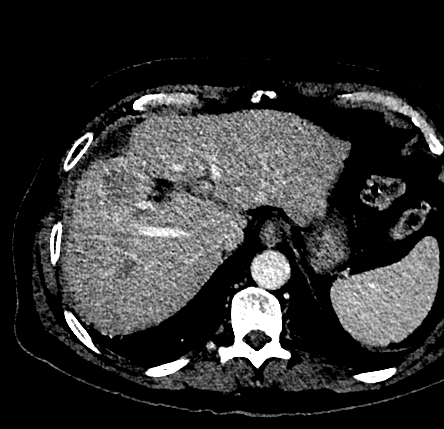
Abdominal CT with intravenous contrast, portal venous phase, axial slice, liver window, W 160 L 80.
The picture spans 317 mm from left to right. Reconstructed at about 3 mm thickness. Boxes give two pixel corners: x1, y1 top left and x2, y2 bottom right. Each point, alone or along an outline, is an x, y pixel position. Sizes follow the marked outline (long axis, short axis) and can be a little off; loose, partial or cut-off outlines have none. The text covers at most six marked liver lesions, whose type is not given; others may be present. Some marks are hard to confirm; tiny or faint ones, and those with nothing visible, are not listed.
This slice shows two marked liver lesions. (1) Round slightly hypoattenuating lesion, 27 x 23 mm, in the right lobe, outline 110,171 124,172 134,178 135,189 137,192 133,198 124,203 115,203 107,196 103,182 103,176. (2) Poorly enhancing, hypoattenuating lesion, in the right lobe, at (127, 267). It is larger on the slices below. Lesion 1 measures about 70 HU against about 85 HU in the liver around it.